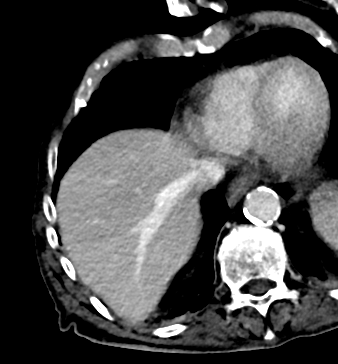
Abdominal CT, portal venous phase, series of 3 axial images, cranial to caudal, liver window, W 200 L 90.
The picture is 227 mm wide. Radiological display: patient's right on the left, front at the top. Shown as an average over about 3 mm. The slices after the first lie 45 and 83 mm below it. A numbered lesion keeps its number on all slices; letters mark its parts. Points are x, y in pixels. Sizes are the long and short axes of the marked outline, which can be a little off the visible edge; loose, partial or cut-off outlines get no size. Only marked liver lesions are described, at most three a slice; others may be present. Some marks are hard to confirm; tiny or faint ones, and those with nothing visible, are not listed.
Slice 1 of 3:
No liver lesion is outlined on this slice.
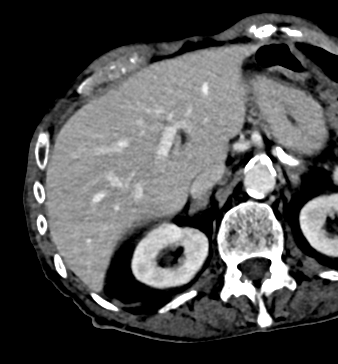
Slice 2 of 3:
No marked lesion here.
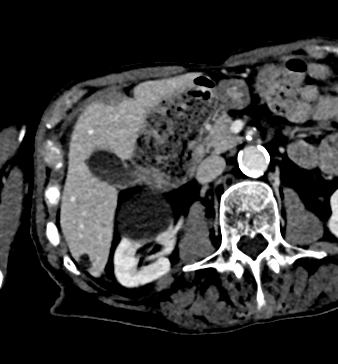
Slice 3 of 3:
Two marked liver lesions are seen on this slice. (1) Hypoattenuating lesion, 1.6 x 1.0 cm, in the right hepatic lobe, toward the front, at (110, 98). (2) 1.0 x 0.8 cm round hypoattenuating lesion in the right hepatic lobe, posteriorly, at (84, 262). Lesion 1 is hypoattenuating to the liver parenchyma by about 35 HU (75 versus 110 HU).
Conclusion: Two liver lesions are marked in the scan in the right lobe.